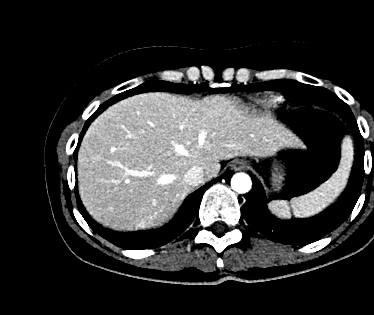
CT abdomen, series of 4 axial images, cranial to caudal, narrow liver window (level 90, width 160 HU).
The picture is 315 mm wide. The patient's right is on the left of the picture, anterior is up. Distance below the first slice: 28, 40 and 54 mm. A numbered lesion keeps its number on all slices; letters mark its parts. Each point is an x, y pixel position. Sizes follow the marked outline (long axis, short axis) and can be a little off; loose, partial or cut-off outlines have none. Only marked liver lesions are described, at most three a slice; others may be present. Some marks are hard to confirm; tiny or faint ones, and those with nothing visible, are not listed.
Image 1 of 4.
No liver lesion is outlined on this slice. Liver attenuation is about 120 HU.
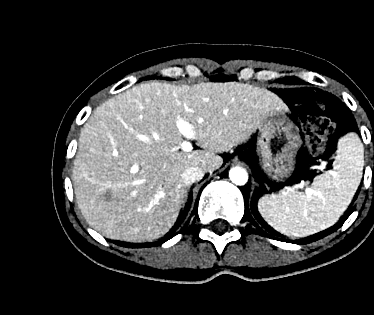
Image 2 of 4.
(1) This slice shows a hypoattenuating lesion in the right lobe, posteriorly. It is larger on the slices below. It lies at (108, 195).
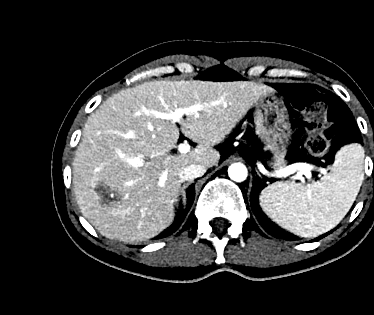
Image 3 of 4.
(1) Ovoid hypoattenuating focal lesion in the right liver lobe, posteriorly, about 25 by 17 mm. Its attenuation is about 75 HU; the adjacent liver is about 120 HU.
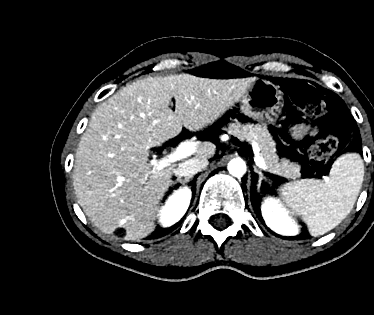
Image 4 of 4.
(2) There is a round hypoattenuating lesion in the right hepatic lobe, posteriorly, measuring about 10 by 10 mm. It measures about 10 HU against about 120 HU in the liver around it. It is well defined. It lies at (120, 233).
IMPRESSION: The scan holds two marked liver lesions in the right lobe. The largest has a longest axial diameter of 25 mm over all slices, spans 26 mm from top to bottom and holds about 5.1 mL.